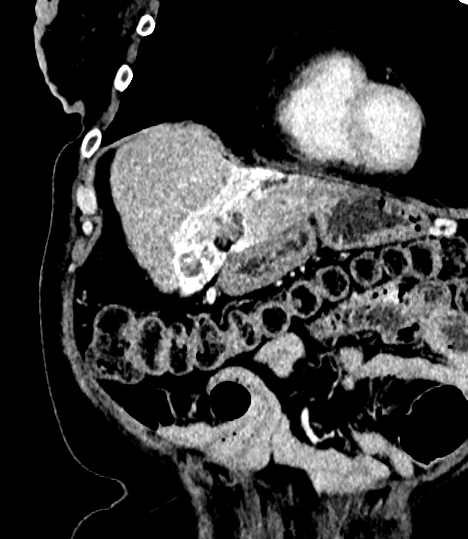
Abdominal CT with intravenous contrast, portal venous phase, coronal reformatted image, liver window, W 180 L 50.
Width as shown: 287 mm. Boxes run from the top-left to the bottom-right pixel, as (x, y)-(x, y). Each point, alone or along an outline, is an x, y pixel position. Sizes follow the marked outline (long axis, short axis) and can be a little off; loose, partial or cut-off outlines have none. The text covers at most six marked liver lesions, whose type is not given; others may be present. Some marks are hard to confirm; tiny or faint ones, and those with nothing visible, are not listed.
Heterogeneous mass in the liver, subcapsular. It lies at (197, 263).